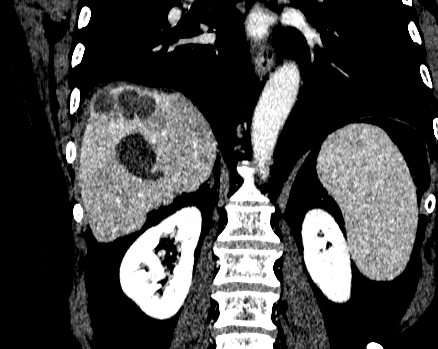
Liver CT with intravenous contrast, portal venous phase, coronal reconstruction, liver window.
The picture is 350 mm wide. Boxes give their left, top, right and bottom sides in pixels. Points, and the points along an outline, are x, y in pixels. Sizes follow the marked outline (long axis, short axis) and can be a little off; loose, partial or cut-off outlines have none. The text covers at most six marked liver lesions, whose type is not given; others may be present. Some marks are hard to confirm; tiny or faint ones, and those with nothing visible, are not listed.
This plane shows two marked liver lesions. (1) 50 x 25 mm hypoattenuating, poorly enhancing mass in the right liver lobe, within left=94, top=89, right=155, bottom=119. (2) Hypoattenuating mass lesion, 44 x 28 mm, in the right liver lobe, within left=116, top=133, right=161, bottom=179. Lesion 1 is hypoattenuating to the liver parenchyma by about 55 HU (50 versus 105 HU). Its margin is well defined.